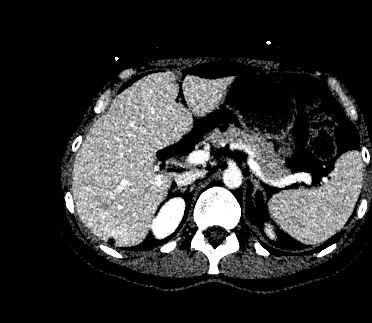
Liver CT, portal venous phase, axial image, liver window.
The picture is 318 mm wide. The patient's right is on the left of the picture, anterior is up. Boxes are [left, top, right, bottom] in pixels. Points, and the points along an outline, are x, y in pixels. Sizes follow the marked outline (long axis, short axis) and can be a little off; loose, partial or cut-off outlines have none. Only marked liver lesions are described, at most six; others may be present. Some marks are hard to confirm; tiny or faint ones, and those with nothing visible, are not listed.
Findings: Two marked liver lesions are seen on this slice. (1) Hypoattenuating focal lesion, 0.8 x 0.6 cm, in the right hepatic lobe, posteriorly, outline 109,238 113,238 114,240 114,243 111,246 107,244. (2) Hypoattenuating focal lesion in the right liver lobe, posteriorly, at (105, 204). This slice passes near its lower end.
Summary: Two liver lesions in the right lobe, the largest 8 mm on this slice.